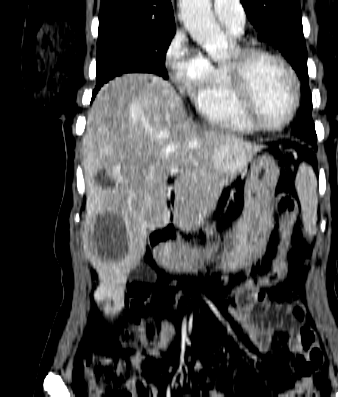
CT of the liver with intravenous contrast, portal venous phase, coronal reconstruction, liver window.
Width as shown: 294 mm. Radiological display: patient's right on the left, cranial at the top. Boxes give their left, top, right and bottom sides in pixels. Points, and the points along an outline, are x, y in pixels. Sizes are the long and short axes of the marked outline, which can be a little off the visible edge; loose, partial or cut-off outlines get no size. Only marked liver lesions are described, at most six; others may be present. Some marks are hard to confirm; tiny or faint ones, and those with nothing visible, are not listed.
Description: Three focal liver lesions are marked on this plane. (1) 4.6 x 3.4 cm poorly enhancing, hypoattenuating lesion in the right hepatic lobe, within left=89, top=211, right=128, bottom=261. (2) Poorly enhancing, hypoattenuating focal lesion in the right hepatic lobe, at (102, 177). Only its margin lies in this plane. (3) Lesion, in the liver, at (226, 156). Lesion 1 is hypoattenuating to the liver parenchyma by about 50 HU (50 versus 100 HU).
Conclusion: Three liver lesions, the largest 4.6 cm on this plane.